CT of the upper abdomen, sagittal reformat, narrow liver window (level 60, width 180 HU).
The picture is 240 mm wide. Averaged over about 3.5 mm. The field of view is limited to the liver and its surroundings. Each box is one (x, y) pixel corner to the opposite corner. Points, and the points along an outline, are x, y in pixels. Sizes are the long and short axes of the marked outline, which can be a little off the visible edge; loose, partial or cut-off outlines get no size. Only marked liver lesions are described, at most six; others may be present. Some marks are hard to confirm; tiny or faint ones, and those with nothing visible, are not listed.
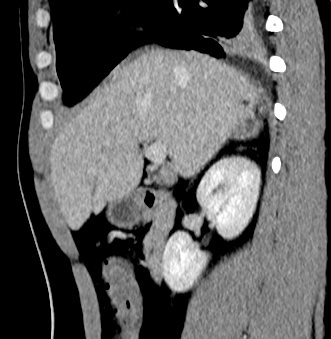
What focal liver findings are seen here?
This plane shows a hypoattenuating lesion in the right lobe, toward the back.
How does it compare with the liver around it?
Its attenuation is about 60 HU; the adjacent liver is about 85 HU.
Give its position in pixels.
Position: (242, 130).